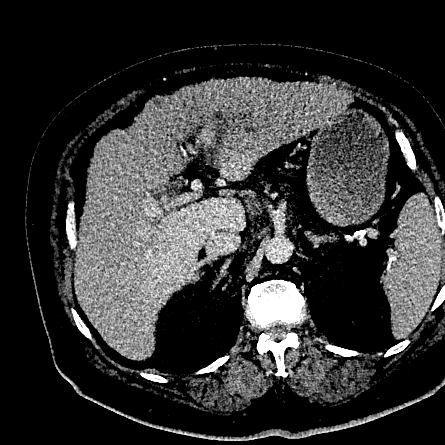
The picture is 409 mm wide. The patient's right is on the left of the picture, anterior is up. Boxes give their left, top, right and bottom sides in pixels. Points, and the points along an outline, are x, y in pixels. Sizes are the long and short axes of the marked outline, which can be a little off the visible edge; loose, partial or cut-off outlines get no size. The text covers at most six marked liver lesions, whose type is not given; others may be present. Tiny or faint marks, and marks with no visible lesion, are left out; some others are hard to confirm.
Liver CT, axial slice, narrow liver window (level 40, width 150 HU).
A lesion is seen in the left lobe. Position: (216, 120).